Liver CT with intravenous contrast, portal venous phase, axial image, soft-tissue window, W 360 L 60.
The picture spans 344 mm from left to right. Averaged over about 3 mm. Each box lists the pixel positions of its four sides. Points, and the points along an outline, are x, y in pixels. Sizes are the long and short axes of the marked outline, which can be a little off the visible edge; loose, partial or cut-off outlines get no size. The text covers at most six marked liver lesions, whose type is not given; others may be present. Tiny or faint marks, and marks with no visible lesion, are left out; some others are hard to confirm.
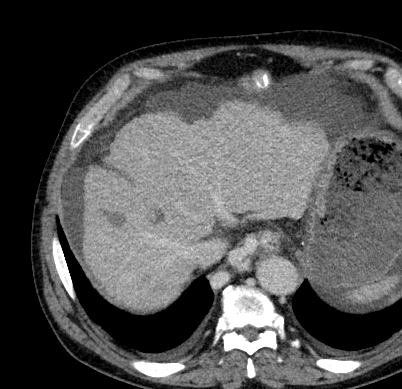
- Findings: There is a poorly enhancing, hypoattenuating focal lesion in the liver, measuring about 1.7 x 1.3 cm.
- Appearance: It is hypoattenuating to the liver parenchyma by about 45 HU (50 versus 95 HU).
- Position: Its outline runs through (114, 212) (123, 214) (125, 217) (125, 222) (119, 227) (112, 225) (107, 219) (107, 214).
- Impression: Poorly enhancing, hypoattenuating focal lesion in the liver, 1.7 cm on this slice.